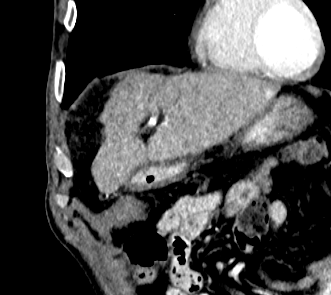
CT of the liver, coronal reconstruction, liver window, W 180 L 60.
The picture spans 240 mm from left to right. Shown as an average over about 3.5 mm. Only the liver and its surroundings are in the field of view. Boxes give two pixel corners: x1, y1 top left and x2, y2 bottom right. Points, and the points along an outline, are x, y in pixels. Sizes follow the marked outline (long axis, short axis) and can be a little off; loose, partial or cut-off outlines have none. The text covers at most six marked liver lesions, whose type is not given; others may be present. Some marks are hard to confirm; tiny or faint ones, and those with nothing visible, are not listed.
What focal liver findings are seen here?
There is a hyperattenuating lesion in the left lobe.
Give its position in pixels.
Position: (266, 94).